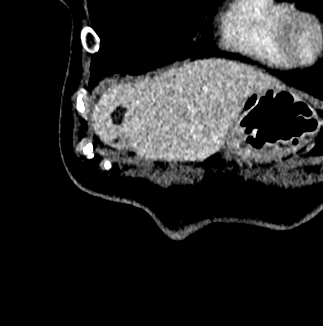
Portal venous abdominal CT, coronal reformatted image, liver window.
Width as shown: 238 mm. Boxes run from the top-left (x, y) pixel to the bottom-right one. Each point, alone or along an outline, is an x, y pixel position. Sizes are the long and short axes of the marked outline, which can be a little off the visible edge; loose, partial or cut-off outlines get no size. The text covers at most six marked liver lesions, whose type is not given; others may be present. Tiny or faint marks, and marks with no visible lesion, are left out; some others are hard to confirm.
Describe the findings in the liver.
An ovoid hypoattenuating lesion is seen in the liver; it measures about 16 by 11 mm on this plane.
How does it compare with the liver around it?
Its attenuation is about 20 HU; the adjacent liver is about 105 HU. Its margin is well defined.
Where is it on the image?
Position: (111, 106) to (125, 125).